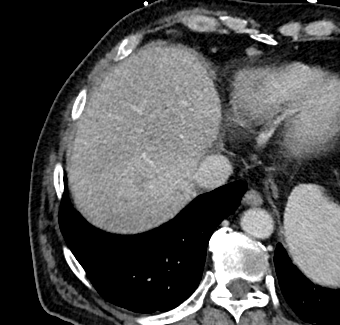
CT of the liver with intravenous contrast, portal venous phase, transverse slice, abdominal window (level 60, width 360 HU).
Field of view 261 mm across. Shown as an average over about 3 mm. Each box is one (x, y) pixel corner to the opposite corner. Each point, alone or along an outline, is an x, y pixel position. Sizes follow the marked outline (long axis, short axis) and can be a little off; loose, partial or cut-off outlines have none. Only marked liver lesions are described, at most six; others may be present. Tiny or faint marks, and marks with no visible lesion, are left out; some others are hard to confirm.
Description: There is a hypoattenuating focal lesion in the right liver lobe. It is larger on the slices below. Position: (141, 180).
Impression: Hypoattenuating focal lesion in the right liver lobe.